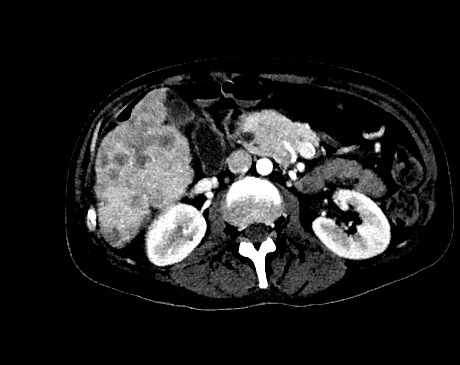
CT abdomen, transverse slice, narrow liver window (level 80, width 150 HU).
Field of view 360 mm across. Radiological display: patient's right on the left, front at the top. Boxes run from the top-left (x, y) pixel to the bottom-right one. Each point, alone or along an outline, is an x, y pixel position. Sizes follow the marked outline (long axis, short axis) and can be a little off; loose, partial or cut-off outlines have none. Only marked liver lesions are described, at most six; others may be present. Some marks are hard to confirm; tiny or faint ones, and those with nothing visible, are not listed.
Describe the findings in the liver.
At least two marked liver lesions are seen on this slice. (1) Large mildly hypoattenuating mass lesion in the right hepatic lobe, at (141, 136). It is larger on the slices above. (2) 1.2 x 1.2 cm round hypoattenuating focal lesion in the right lobe, toward the back, within (106, 228) to (120, 242).
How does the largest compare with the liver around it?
Lesion 1's attenuation is about 85 HU; the adjacent liver is about 100 HU. Its outline is notched, as when neighboring lesions touch.